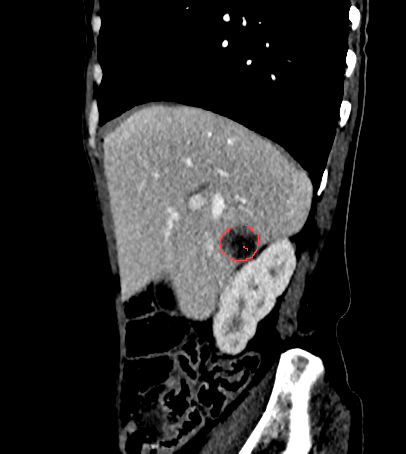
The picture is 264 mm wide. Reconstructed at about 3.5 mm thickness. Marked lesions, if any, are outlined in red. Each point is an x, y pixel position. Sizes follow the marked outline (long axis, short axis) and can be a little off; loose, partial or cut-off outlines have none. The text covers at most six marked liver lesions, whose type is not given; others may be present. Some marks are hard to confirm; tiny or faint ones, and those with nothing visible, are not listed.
CT of the upper abdomen, portal venous phase, sagittal reformatted image, liver window, W 160 L 100.
Rounded hypoattenuating lesion in the right hepatic lobe, about 25 by 23 mm. It is hypoattenuating to the liver parenchyma by about 65 HU (45 versus 110 HU). It enhances only in part, measuring from about 15 to 75 HU.